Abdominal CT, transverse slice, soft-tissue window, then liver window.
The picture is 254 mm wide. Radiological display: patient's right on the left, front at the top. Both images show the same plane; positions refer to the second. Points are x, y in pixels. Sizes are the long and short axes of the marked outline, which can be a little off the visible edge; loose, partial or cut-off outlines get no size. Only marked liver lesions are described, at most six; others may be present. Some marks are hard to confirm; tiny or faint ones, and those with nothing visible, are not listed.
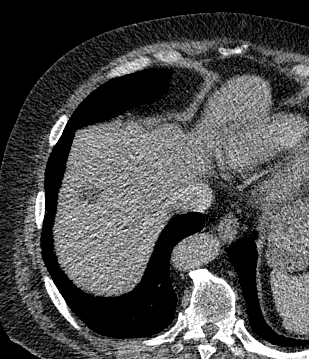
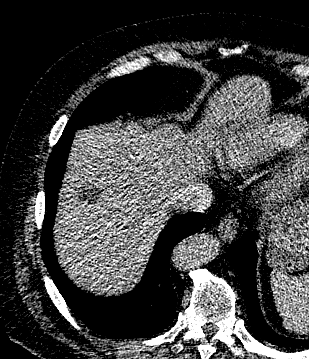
Description: Hypoattenuating lesion in the right hepatic lobe, about 18 by 14 mm. It measures about 15 HU against about 70 HU in the liver around it. Its margin is well defined.
Conclusion: Hypoattenuating lesion in the right hepatic lobe, 1.8 cm on this slice.